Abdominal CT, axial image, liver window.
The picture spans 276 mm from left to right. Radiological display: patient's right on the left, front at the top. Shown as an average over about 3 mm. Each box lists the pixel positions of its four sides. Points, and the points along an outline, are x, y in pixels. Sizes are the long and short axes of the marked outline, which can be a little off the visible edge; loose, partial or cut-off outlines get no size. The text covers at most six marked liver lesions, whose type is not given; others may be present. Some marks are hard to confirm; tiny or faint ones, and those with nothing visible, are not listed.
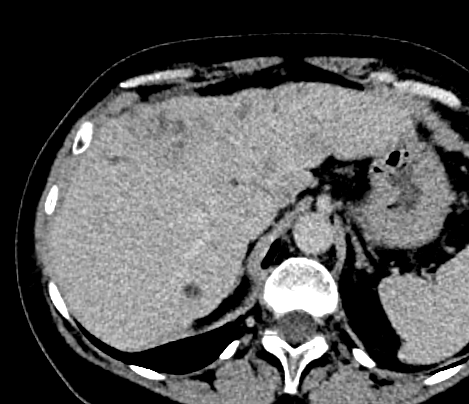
Description: This slice shows at least four marked areas, which belong to at least three liver lesions. (1a) Mildly hypoattenuating part, in the liver, at (173, 136). This slice passes near its upper end. (1b) Hypoattenuating part, in the right hepatic lobe, at (117, 159). This slice passes near its upper end. (2) 1.1 x 0.9 cm round hypoattenuating lesion in the right hepatic lobe, posteriorly, within left=184, top=284, right=201, bottom=299. (3) Ovoid hypoattenuating lesion, in the left hepatic lobe, at (244, 109). It is larger on the slices above. Part 1a's attenuation is about 60 HU; the adjacent liver is about 75 HU. Its outline is notched, as when neighboring lesions touch.
Summary: Multiple liver lesions in both lobes. All are hypoattenuating to the liver.